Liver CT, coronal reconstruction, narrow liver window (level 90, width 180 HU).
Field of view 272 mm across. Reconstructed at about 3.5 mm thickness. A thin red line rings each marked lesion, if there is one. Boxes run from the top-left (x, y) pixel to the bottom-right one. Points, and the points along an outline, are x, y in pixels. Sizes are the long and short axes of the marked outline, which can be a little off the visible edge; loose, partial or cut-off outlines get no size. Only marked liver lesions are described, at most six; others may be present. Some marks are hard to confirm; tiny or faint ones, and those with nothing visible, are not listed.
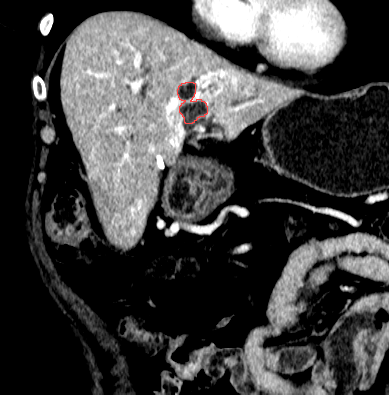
{"findings": "A hypoattenuating lesion is seen in the liver; it measures about 2.8 x 1.9 cm overall on this plane.", "appearance": "It measures about 35 HU against about 125 HU in the liver around it. Its outline is notched, as when neighboring lesions touch. It is well defined.", "impression": "Hypoattenuating lesion in the liver, up to 2.8 cm here."}